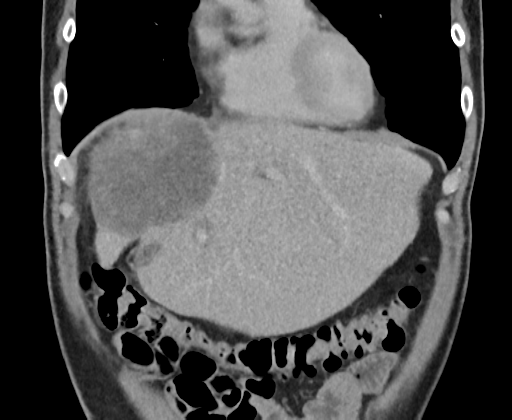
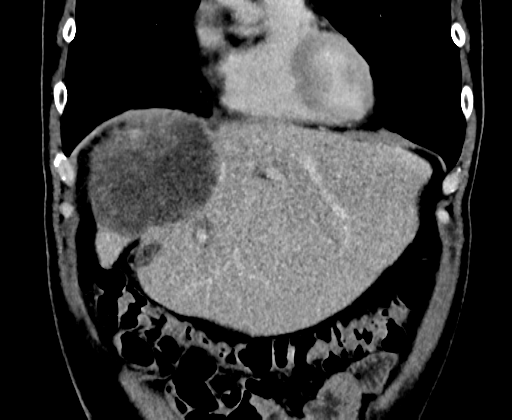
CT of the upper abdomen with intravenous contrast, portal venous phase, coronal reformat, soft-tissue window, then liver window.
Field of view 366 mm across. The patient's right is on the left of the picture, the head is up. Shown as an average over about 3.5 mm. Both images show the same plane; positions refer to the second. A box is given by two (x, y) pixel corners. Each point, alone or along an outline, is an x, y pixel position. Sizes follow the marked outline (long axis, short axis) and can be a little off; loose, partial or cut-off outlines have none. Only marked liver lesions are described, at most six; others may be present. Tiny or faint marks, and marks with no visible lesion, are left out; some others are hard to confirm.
{"findings": "There is a large hypoattenuating, poorly enhancing mass lesion mostly in the right hepatic lobe, abutting the liver capsule.", "appearance": "It measures about 40 HU against about 90 HU in the liver around it.", "position": "(171, 164).", "impression": "Large hypoattenuating, poorly enhancing mass lesion mostly in the right hepatic lobe."}